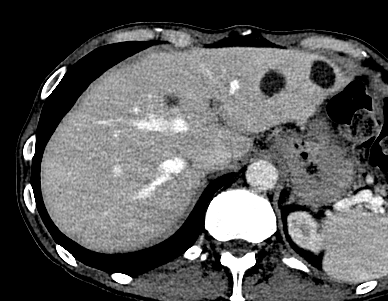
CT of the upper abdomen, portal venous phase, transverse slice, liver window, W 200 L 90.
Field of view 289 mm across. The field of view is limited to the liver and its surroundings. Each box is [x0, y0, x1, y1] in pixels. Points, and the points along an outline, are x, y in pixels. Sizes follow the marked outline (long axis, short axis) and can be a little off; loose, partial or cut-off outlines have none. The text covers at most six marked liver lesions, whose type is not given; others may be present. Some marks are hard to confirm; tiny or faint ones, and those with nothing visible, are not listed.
{"findings": "Three marked liver lesions are seen on this slice. (1) 24 x 21 mm rounded hypoattenuating lesion in the left lobe, outline 315,60 322,60 327,64 330,64 335,69 336,80 331,87 321,88 313,84 309,80 309,71 311,69 312,63. (2) Round hypoattenuating lesion, 21 x 17 mm, in the left hepatic lobe, outline 271,70 277,71 283,75 285,85 277,93 269,96 262,92 260,84 264,75. (3) Rounded hypoattenuating, poorly enhancing lesion in the liver, at (171, 100). It is larger on the slices above.", "appearance": "Lesion 1's attenuation is about 10 HU; the adjacent liver is about 105 HU. It is well circumscribed.", "impression": "Multiple liver lesions, up to 2.4 cm here. All are hypoattenuating to the liver."}